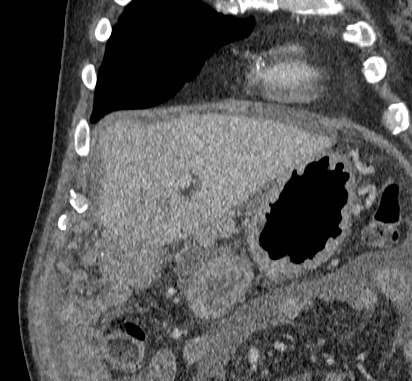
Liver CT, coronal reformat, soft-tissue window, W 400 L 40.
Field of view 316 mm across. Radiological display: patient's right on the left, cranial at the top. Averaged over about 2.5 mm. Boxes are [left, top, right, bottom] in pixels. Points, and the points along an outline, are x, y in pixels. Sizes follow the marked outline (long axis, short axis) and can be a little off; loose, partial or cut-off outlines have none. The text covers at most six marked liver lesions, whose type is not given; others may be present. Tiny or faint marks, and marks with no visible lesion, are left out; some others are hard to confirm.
Findings: There is a focal lesion in the liver. It lies at (163, 203).
Conclusion: Focal lesion in the liver.